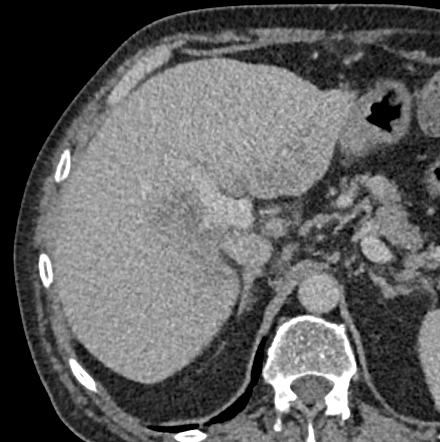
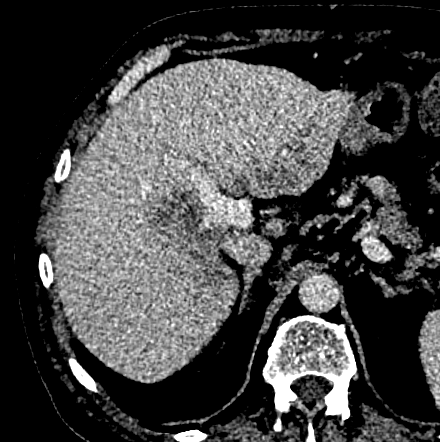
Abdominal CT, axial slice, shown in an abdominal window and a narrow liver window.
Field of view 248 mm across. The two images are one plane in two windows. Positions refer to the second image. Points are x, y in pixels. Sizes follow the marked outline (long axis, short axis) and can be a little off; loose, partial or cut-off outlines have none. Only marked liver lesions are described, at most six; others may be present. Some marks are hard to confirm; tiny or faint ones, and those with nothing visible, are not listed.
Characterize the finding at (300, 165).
Hypoattenuating mass lesion mainly in the left lobe, subcapsular. Its attenuation is about 75 HU; the adjacent liver is about 95 HU. Its attenuation is heterogeneous, from about 45 to 105 HU. Its outline is notched, as when neighboring lesions touch.
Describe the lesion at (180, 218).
Large hypoattenuating mass lesion mainly in the right lobe. It is hypoattenuating to the liver parenchyma by about 25 HU (70 versus 95 HU). It is heterogeneous, ranging from about 40 to 100 HU.